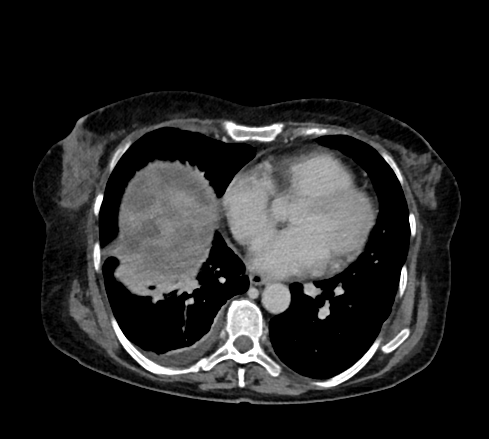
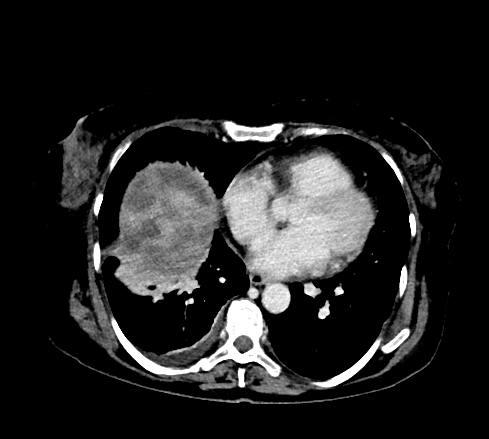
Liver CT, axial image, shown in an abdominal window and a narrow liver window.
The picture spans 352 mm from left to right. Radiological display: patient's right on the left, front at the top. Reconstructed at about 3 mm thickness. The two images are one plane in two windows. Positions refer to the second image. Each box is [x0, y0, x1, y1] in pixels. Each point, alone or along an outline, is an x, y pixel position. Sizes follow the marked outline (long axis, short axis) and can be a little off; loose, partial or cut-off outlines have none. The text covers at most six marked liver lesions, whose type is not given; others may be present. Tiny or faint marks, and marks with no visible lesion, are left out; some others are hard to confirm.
A large hypoattenuating mass is seen in the liver. It measures about 40 HU against about 65 HU in the liver around it. It could be a cluster of lesions or two adjacent lesions that have merged. Position: (178, 257).